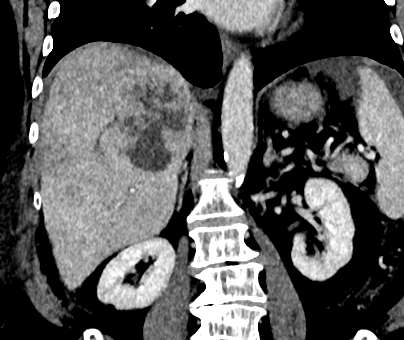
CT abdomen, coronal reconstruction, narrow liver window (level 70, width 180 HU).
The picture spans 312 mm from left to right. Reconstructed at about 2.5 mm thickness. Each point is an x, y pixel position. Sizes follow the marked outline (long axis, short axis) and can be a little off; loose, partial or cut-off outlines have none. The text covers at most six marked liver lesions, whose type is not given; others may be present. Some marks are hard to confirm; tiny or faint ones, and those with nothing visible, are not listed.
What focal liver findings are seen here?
A large hypoattenuating mass is seen mainly in the right lobe.
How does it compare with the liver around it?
Its attenuation is about 45 HU; the adjacent liver is about 90 HU. Its attenuation is heterogeneous, from about 25 to 80 HU.
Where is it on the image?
It lies at (157, 114).